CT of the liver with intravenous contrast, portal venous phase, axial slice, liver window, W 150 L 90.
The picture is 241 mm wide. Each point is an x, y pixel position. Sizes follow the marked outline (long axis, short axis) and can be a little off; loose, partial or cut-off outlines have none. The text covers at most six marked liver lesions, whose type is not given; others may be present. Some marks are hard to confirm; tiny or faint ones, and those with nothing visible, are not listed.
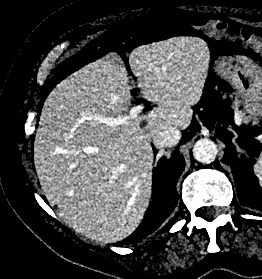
FINDINGS: Two focal liver lesions are marked on this slice. (1) Hypoattenuating lesion in the right lobe, at (143, 123). It is larger on the slices below. (2) 5 mm hypoattenuating focal lesion in the right lobe, posteriorly, at (56, 208). At this size, lesion 2 is too small to characterize.
IMPRESSION: Multiple liver lesions in the right lobe.